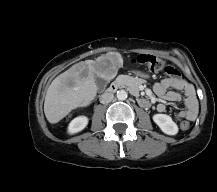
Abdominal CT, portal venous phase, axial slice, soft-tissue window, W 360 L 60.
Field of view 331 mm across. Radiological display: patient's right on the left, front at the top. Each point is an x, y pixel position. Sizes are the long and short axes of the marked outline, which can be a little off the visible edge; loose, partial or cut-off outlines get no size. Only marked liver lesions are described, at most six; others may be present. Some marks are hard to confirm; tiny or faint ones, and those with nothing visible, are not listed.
Description: One marked liver lesion appears as two separate parts on this slice. (1a) 4.4 x 3.4 cm hypoattenuating part in the liver, at (108, 65). (1b) Hypoattenuating part, mainly in the right lobe, at (81, 71). Part 1a is hypoattenuating to the liver parenchyma by about 40 HU (70 versus 110 HU).